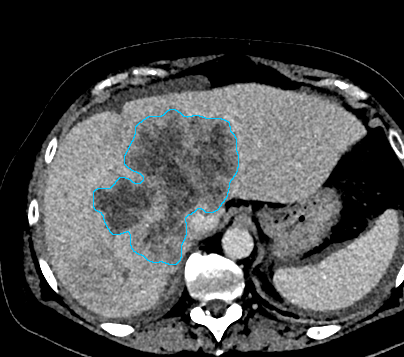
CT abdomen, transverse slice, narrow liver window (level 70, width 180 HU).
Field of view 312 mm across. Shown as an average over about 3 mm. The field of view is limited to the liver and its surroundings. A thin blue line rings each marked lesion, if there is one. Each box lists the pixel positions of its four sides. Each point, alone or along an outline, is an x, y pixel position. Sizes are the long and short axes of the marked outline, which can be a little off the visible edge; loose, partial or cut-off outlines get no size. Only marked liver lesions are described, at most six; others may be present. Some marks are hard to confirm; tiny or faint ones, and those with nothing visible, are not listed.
A lobulated hypoattenuating lesion is seen in the liver; it measures about 124 x 89 mm overall on this slice. It is hypoattenuating to the liver parenchyma by about 40 HU (50 versus 90 HU). It is heterogeneous, ranging from about 25 to 80 HU. It may consist of adjoining lesions.